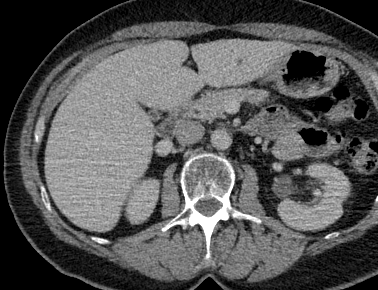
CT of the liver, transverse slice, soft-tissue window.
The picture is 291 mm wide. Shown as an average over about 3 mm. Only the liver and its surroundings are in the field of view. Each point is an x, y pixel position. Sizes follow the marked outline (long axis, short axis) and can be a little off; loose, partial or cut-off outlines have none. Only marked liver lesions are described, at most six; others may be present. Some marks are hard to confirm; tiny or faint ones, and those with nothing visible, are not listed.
On this image: There is a hypoattenuating lesion in the left lobe, measuring about 6 mm. It is too small to characterize. It lies at (239, 61).
Impression: Hypoattenuating lesion in the left lobe, 6 mm on this slice.